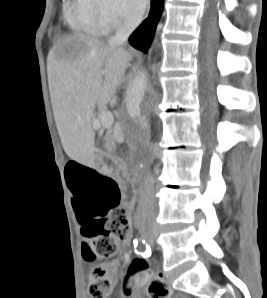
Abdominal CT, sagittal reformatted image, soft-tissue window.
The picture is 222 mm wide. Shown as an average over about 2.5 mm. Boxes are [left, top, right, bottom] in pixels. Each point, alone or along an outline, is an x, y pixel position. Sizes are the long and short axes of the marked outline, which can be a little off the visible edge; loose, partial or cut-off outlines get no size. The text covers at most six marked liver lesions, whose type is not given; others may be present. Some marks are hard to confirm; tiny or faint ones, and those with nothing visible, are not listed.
FINDINGS: A hypoattenuating lesion is seen in the left lobe; it measures about 30 x 23 mm on this plane. Its attenuation is about 65 HU; the adjacent liver is about 100 HU. Its edge follows 71,35 78,36 80,39 84,41 88,47 88,51 74,62 62,62 61,60 57,59 54,56 55,42 58,37.
IMPRESSION: Hypoattenuating lesion in the left lobe, up to 3.0 cm here.